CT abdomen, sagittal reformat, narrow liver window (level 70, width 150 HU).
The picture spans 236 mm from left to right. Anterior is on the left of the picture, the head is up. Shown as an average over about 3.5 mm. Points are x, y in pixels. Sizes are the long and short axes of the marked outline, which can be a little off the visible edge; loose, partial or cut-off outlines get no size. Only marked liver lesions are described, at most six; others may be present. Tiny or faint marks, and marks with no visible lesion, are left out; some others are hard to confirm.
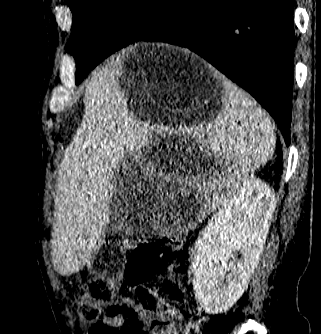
On this image: This plane shows at least two marked areas that join into one lesion outside it. (1a) 10.1 x 7.2 cm hypoattenuating part in the right liver lobe, at (161, 190). (1b) 8.1 x 6.1 cm ovoid hypoattenuating part in the right lobe, abutting the liver capsule, at (163, 85). Part 1a's attenuation is about 40 HU; the adjacent liver is about 85 HU.